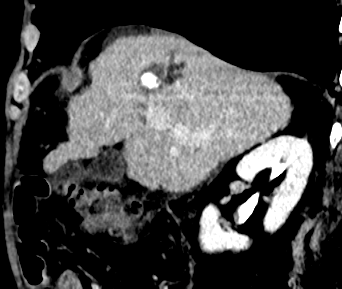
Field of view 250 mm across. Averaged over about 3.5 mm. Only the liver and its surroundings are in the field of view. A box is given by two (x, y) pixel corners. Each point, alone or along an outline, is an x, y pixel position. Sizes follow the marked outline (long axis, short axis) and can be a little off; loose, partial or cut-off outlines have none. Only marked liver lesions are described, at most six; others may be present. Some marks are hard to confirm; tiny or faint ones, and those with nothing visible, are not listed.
CT of the upper abdomen, sagittal reformatted image, liver window.
Findings: There is an ovoid heterogeneous lesion in the liver, measuring about 2.6 x 1.8 cm. A markedly hyperattenuating focus of over 300 HU lies within it at (148, 79). It lies within (139, 63)-(167, 93).
IMPRESSION: Ovoid heterogeneous lesion in the liver, 2.6 cm on this plane.